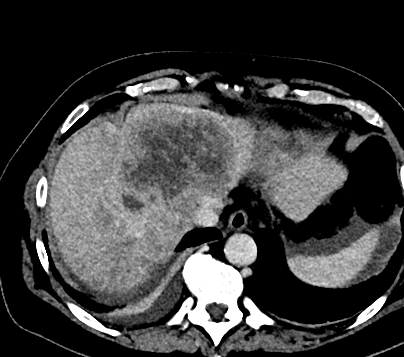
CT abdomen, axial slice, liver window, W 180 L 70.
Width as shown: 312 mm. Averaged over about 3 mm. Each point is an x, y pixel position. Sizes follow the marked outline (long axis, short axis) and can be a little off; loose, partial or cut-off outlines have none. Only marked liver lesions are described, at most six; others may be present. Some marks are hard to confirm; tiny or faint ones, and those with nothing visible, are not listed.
{"findings": "One marked liver lesion appears as at least two separate parts on this slice. (1a) 9.9 x 7.8 cm hypoattenuating part in the liver, at (170, 154). (1b) Slightly hypoattenuating part in the liver, at (187, 207).", "appearance": "Part 1a measures about 45 HU against about 85 HU in the liver around it."}